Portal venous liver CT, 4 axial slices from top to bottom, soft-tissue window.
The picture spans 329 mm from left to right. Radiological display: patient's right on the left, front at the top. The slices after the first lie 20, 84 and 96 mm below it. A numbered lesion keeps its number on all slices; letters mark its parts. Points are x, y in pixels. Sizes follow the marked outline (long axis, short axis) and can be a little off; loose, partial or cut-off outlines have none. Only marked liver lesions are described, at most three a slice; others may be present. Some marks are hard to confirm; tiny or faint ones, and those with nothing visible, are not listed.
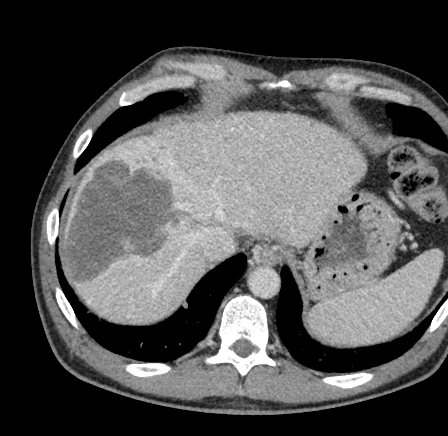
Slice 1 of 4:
(1) A hypoattenuating mass is seen mostly in the right hepatic lobe; it measures about 10.1 x 7.4 cm on this slice. It is hypoattenuating to the liver parenchyma by about 90 HU (30 versus 120 HU). Its margin is well defined.
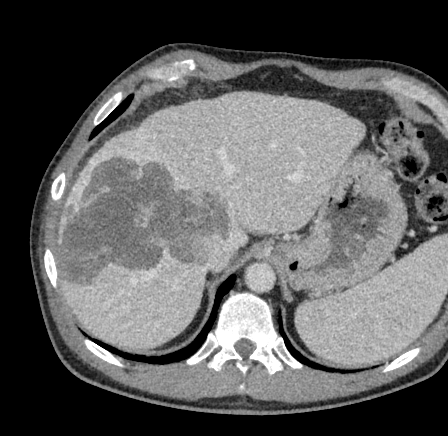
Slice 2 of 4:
(1) This slice shows a lobulated hypoattenuating mass lesion mostly in the right hepatic lobe, about 13.2 x 8.6 cm overall. It is hypoattenuating to the liver parenchyma by about 80 HU (40 versus 120 HU). It is partially enhancing, ranging from about 10 to 85 HU.
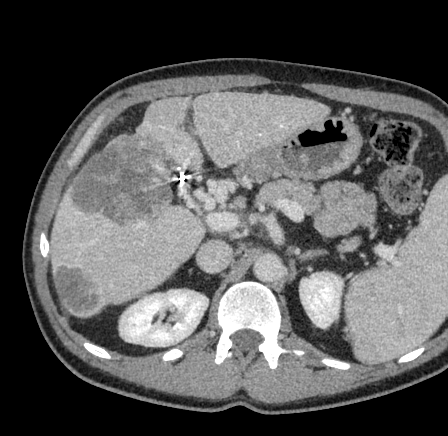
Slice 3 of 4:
This slice shows two marked liver lesions. (1) Hypoattenuating mass, 7.8 x 6.1 cm, mainly in the right lobe, subcapsular, at (122, 182). (2) 3.9 x 2.6 cm ovoid hypoattenuating, poorly enhancing lesion in the right liver lobe, posteriorly, subcapsular, at (76, 290). Lesion 1 is hypoattenuating to the liver parenchyma by about 70 HU (50 versus 120 HU). It is partially enhancing, ranging from about 25 to 90 HU.
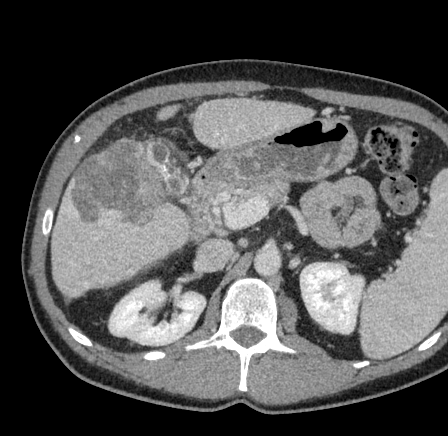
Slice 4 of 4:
(1) This slice shows a large hypoattenuating mass mainly in the right lobe, subcapsular. Its attenuation is about 50 HU; the adjacent liver is about 115 HU. It enhances only in part, measuring from about 25 to 90 HU. It lies at (124, 179).
Conclusion: These slices show two marked liver lesions in the right lobe.